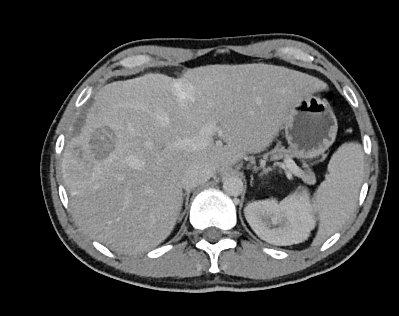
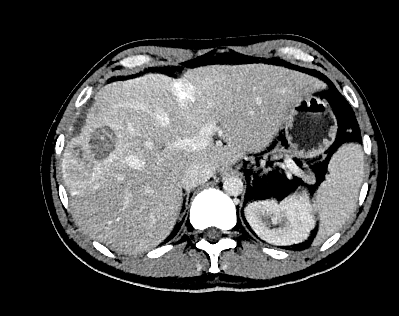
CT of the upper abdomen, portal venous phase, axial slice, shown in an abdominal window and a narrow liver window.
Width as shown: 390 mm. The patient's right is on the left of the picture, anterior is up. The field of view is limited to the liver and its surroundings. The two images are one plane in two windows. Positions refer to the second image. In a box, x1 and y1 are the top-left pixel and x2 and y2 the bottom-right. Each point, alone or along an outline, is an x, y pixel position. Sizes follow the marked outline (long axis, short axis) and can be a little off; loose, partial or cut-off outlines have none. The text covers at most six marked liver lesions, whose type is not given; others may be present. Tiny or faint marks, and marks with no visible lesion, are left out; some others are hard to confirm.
- Findings: Two marked liver lesions are seen on this slice. (1) Large ovoid faintly hypoattenuating mass in the right lobe, at (86, 155). This slice passes near its lower end. (2) Hyperattenuating lesion, in the left lobe, at (183, 89). This slice passes near its lower end.
- Appearance: Lesion 1 is hypoattenuating to the liver parenchyma by about 15 HU (75 versus 90 HU).
- Impression: Two liver lesions in both lobes on this slice.